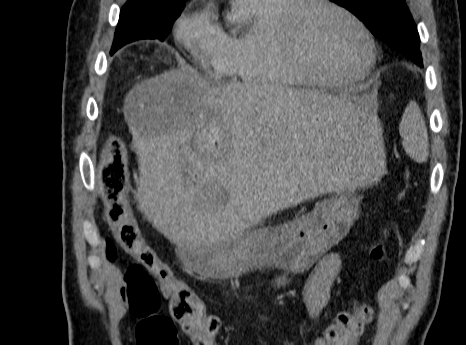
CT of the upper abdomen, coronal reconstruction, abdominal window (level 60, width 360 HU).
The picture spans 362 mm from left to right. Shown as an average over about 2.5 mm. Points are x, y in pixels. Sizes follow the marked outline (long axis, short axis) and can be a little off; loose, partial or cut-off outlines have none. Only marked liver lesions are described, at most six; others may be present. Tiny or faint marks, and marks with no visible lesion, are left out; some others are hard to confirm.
On this image: One marked liver lesion appears as three separate parts on this plane. (1a) Lobulated hypoattenuating part in the liver, 9.0 x 6.0 cm overall, at (176, 102). (1b) 3.0 x 2.4 cm hypoattenuating part in the liver, at (212, 196). (1c) Hypoattenuating part, in the liver, at (189, 177). Part 1a's attenuation is about 45 HU; the adjacent liver is about 70 HU. It could be a cluster of lesions or two adjacent lesions that have merged.